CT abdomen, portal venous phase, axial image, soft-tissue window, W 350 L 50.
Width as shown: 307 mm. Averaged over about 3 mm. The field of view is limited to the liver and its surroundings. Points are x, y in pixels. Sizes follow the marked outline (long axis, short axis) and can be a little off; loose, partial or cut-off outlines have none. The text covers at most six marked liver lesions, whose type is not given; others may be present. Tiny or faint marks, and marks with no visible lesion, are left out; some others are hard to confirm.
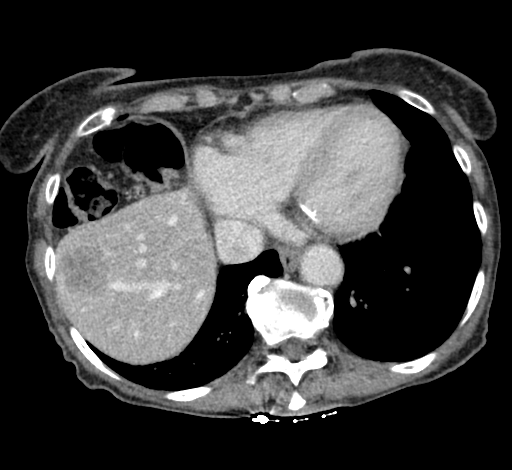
Description: Round hypoattenuating mass in the right lobe, about 3.3 x 3.0 cm. Its attenuation is about 75 HU; the adjacent liver is about 110 HU.
Impression: Round hypoattenuating mass in the right lobe, 3.3 cm on this slice.